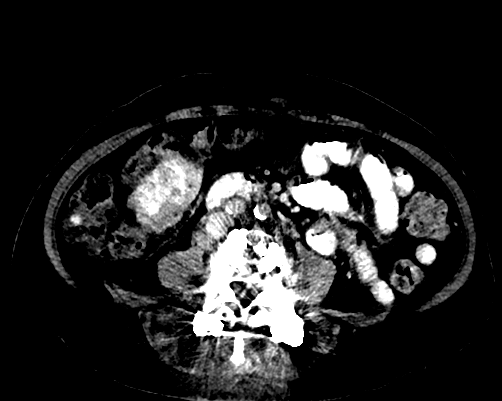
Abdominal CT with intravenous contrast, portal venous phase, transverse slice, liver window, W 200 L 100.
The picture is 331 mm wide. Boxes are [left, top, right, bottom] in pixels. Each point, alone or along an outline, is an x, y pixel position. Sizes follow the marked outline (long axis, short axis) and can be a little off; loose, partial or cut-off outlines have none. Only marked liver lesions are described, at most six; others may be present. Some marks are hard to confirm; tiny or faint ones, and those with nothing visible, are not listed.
There is an oval lesion mostly in the right hepatic lobe. This slice passes near its lower end. It enhances unevenly. Location on the image: (158, 198).